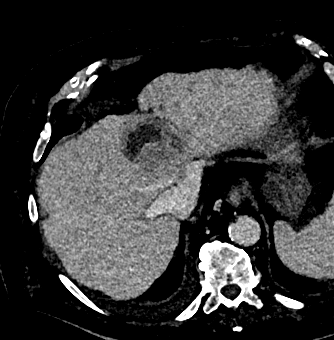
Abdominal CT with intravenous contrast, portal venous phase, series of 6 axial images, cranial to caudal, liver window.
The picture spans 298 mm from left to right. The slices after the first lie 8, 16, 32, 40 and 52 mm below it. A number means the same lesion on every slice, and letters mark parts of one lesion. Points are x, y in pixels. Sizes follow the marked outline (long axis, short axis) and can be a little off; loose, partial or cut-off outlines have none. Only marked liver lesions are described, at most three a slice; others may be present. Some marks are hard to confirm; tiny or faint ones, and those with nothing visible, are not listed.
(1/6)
(1) There is a large oval hypoattenuating mass in the liver. This slice passes near its upper end. It measures about 70 HU against about 100 HU in the liver around it. It is partially enhancing, ranging from about 25 to 95 HU. It lies at (157, 142).
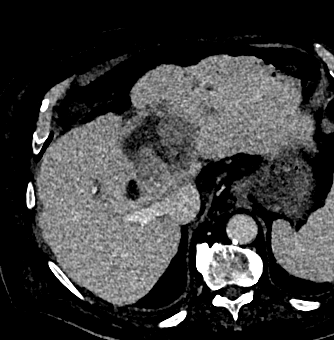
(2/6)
Two marked liver lesions are seen on this slice. (1) Rounded hypoattenuating lesion, 72 by 68 mm, in the liver, at (162, 145). (2) Ovoid hypoattenuating focal lesion, 18 by 13 mm, in the right liver lobe, at (132, 192). Lesion 1 measures about 65 HU against about 100 HU in the liver around it. It is partially enhancing, ranging from about 25 to 95 HU.
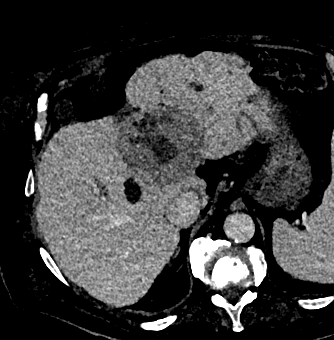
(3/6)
This slice shows two marked liver lesions. (1) Hypoattenuating lesion, 88 by 76 mm, in the liver, at (164, 146). (2) 21 by 14 mm ovoid hypoattenuating lesion in the right hepatic lobe, at (132, 190). Lesion 1's attenuation is about 70 HU; the adjacent liver is about 100 HU. It enhances only in part, measuring from about 30 to 90 HU.
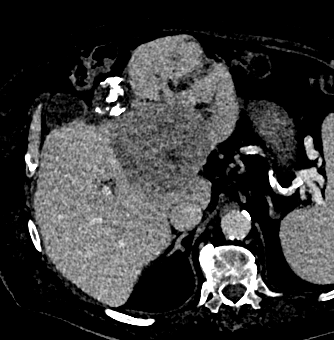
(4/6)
(1) This slice shows a large hypoattenuating mass lesion in the liver. Its attenuation is about 75 HU; the adjacent liver is about 100 HU. Its attenuation is heterogeneous, from about 40 to 105 HU. Position: (161, 146).
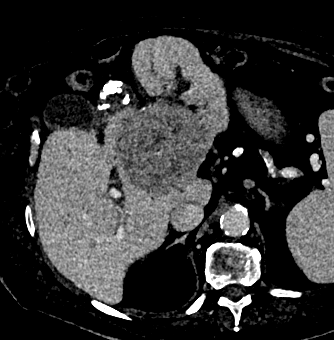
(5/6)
(1) This slice shows a large lobulated hypoattenuating lesion in the liver, subcapsular. It is hypoattenuating to the liver parenchyma by about 25 HU (75 versus 100 HU). It may consist of adjoining lesions. Location on the image: (160, 147).
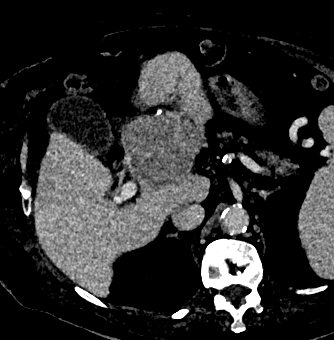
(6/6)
(1) This slice shows a round hypoattenuating mass lesion in the liver, about 76 by 69 mm. It is hypoattenuating to the liver parenchyma by about 20 HU (80 versus 100 HU).
Summary: Two liver lesions are marked in the scan in both lobes.